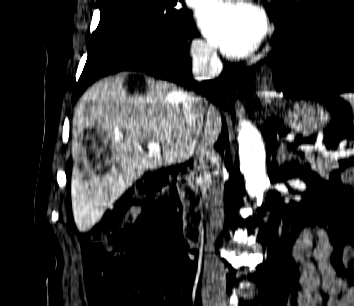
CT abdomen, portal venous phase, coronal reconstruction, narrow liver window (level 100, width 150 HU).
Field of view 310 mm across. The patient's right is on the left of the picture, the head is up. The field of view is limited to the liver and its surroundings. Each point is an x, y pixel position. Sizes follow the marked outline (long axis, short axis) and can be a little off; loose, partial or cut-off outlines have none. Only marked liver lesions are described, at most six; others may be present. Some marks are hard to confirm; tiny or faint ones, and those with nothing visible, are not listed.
Description: Two marked liver lesions are seen on this plane. (1) Hypoattenuating mass lesion, in the right hepatic lobe, at (98, 156). (2) Hypoattenuating lesion, 24 by 23 mm, in the right hepatic lobe, subcapsular, at (135, 83). Lesion 1 measures about 70 HU against about 120 HU in the liver around it. It enhances unevenly, from about 45 to 100 HU.
IMPRESSION: Two liver lesions in the right lobe on this plane.